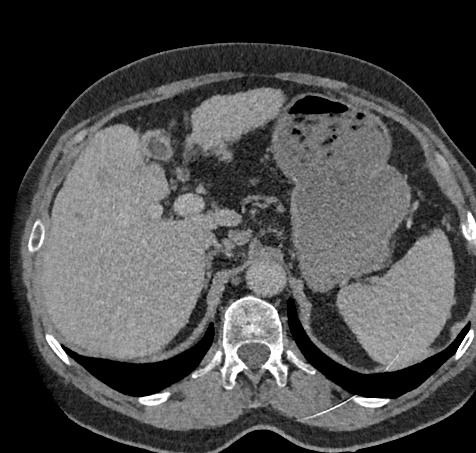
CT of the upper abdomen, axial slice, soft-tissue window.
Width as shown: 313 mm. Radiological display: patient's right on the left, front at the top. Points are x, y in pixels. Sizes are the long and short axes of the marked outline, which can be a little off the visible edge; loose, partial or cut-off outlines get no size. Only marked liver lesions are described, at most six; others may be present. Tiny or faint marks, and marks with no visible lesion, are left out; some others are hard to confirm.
FINDINGS: This slice shows a rounded hypoattenuating lesion in the right hepatic lobe, about 15 x 13 mm. It is hypoattenuating to the liver parenchyma by about 20 HU (65 versus 85 HU). It lies at (106, 176).
IMPRESSION: Rounded hypoattenuating lesion in the right hepatic lobe, up to 1.5 cm here.